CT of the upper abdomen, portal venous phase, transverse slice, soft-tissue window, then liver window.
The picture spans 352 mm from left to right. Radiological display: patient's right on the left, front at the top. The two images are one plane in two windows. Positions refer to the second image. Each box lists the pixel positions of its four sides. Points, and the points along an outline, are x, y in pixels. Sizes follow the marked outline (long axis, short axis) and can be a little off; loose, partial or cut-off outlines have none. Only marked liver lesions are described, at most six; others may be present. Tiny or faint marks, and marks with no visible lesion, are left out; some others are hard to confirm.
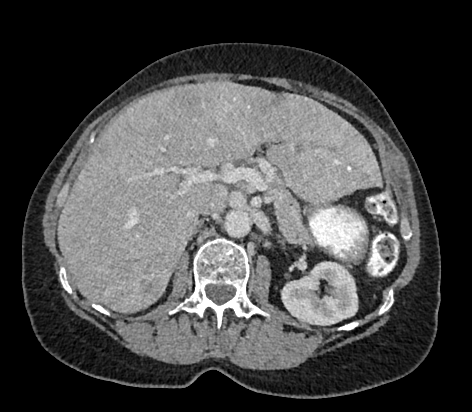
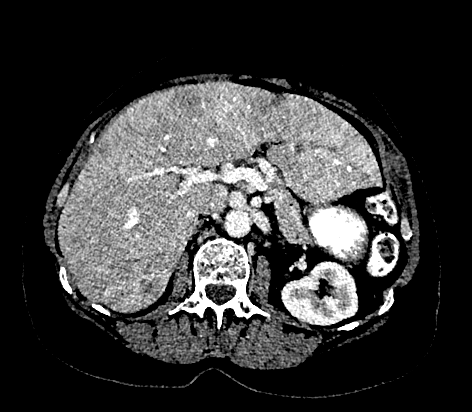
This slice shows at least four marked areas, which belong to at least three liver lesions. (1a) Part with heterogeneous contrast enhancement, in the right lobe, posteriorly, at (123, 268). (2) Rounded faintly hypoattenuating lesion, 2.5 x 2.2 cm, in the left hepatic lobe, outline (184, 88) (193, 90) (200, 98) (200, 112) (194, 116) (178, 116) (172, 109) (171, 98) (174, 92) (178, 89). (1b) 1.7 x 1.6 cm round hypoattenuating part in the right liver lobe, posteriorly, abutting the liver capsule, outline (149, 278) (155, 278) (159, 280) (162, 284) (162, 288) (158, 295) (151, 299) (143, 296) (141, 292) (142, 280). (3) 0.7 cm hypoattenuating lesion in the left lobe, outline (297, 144) (300, 144) (302, 146) (302, 149) (299, 152) (295, 150) (295, 145). Lesion 3 is too small to characterize.